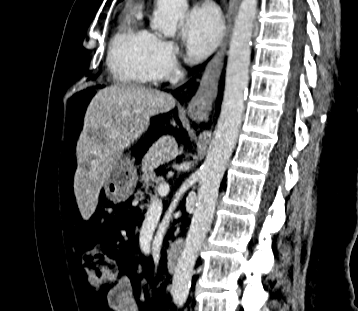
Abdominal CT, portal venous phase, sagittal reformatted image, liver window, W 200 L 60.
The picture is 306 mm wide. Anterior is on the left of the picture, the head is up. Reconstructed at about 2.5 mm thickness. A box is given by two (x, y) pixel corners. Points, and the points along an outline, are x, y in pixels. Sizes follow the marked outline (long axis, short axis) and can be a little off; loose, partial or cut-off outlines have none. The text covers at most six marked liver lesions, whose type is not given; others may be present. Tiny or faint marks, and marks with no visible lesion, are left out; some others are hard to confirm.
Two focal liver lesions are marked on this plane. (1) 18 x 13 mm oval hypoattenuating focal lesion in the left lobe, outline (99, 126) (104, 127) (105, 129) (106, 133) (105, 142) (98, 142) (97, 140) (89, 136) (87, 133) (89, 129) (93, 129) (94, 127). (2) Hypoattenuating focal lesion in the left lobe, at (86, 166). Lesion 1 measures about 55 HU against about 80 HU in the liver around it.